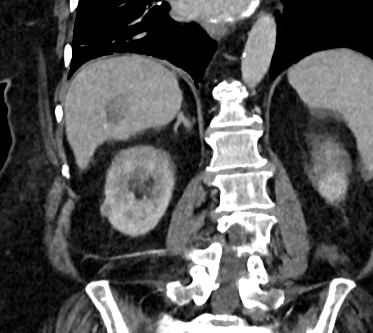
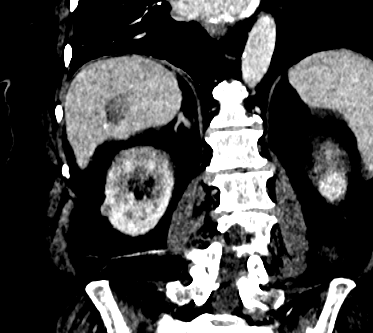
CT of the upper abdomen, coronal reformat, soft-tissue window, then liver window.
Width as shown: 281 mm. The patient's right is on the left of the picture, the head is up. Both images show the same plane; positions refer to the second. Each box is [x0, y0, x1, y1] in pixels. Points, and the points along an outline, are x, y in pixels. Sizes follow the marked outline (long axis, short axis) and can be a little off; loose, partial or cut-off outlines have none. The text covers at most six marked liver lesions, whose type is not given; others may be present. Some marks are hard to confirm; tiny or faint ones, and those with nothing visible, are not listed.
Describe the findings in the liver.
Oval hypoattenuating lesion in the right liver lobe, about 26 by 18 mm.
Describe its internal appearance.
Its attenuation is about 60 HU; the adjacent liver is about 90 HU.
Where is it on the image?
Its edge follows 119,93 126,94 129,102 129,109 125,117 118,124 111,124 106,120 104,107 108,99 116,96.